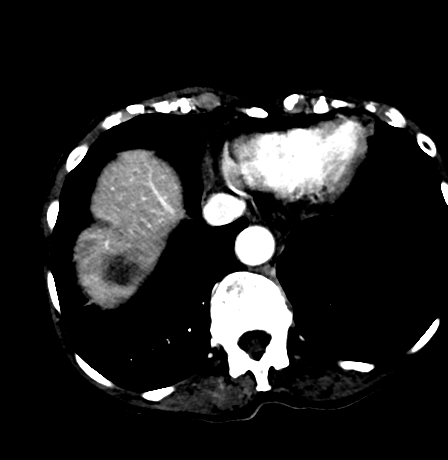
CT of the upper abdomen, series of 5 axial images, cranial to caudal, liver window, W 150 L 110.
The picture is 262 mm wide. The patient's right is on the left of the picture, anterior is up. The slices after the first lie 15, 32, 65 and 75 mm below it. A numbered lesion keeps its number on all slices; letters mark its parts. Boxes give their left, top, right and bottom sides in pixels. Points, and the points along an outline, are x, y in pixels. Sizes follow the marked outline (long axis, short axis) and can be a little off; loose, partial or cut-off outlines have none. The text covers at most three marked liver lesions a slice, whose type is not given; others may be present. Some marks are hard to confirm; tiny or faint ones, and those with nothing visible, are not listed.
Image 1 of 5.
(1) Hypoattenuating focal lesion in the right liver lobe. It is larger on the slices below. Its attenuation is about 60 HU; the adjacent liver is about 115 HU. It lies at (119, 272).
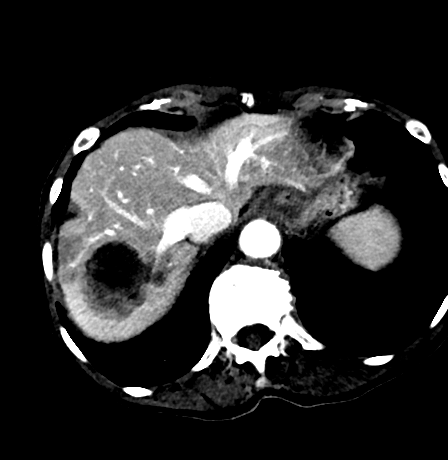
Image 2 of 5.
(1) This slice shows a round hypoattenuating mass in the right hepatic lobe, about 52 x 45 mm. It measures about 50 HU against about 130 HU in the liver around it. It is heterogeneous. It lies within left=82, top=242, right=168, bottom=317.
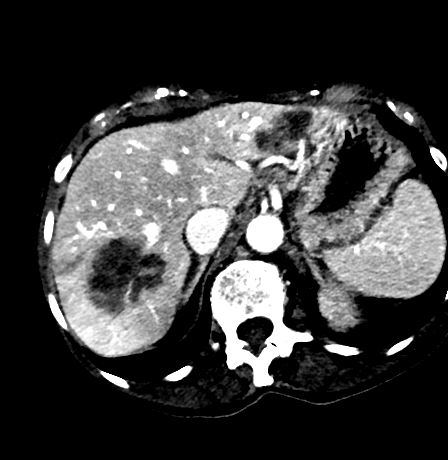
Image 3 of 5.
Two focal liver lesions are marked on this slice. (1) Hypoattenuating mass lesion, 50 x 40 mm, in the right hepatic lobe, within left=87, top=238, right=165, bottom=314. (2) Ovoid hypoattenuating lesion, 37 x 20 mm, in the left liver lobe, within left=255, top=110, right=310, bottom=154. Lesion 1's attenuation is about 60 HU; the adjacent liver is about 140 HU. It is heterogeneous, ranging from about 40 to 100 HU.
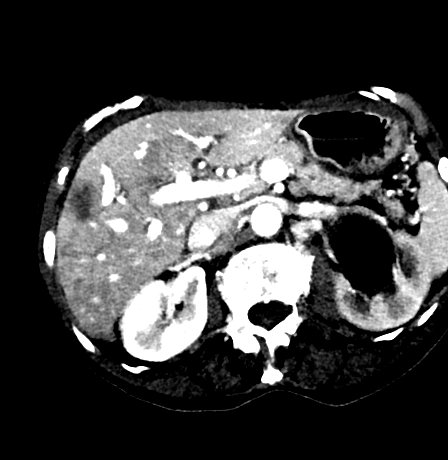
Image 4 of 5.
(3) Hypoattenuating lesion in the right lobe. It is hypoattenuating to the liver parenchyma by about 55 HU (80 versus 135 HU). Position: (84, 201).
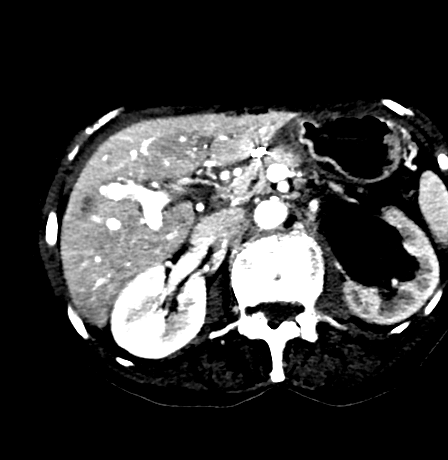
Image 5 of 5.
(3) There is a hypoattenuating focal lesion in the right hepatic lobe. It is larger on the slices above. It is hypoattenuating to the liver parenchyma by about 45 HU (95 versus 140 HU). It lies at (87, 203).
Summary: Three liver lesions are marked in the scan in both lobes. The largest has a longest axial diameter of 55 mm over all slices, spans 50 mm from top to bottom and holds about 56 mL.